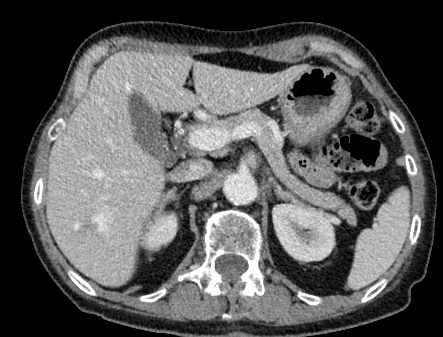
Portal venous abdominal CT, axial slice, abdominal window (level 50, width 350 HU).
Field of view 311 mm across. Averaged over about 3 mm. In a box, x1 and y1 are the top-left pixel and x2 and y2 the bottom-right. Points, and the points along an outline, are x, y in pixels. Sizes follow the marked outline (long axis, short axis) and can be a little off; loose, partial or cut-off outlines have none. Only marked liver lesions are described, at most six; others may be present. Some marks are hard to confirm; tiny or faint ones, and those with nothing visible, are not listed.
A hyperattenuating focal lesion is seen in the right lobe. This slice passes near its upper end. It is hyperattenuating to the liver parenchyma by about 40 HU (150 versus 110 HU). It lies at (103, 220).